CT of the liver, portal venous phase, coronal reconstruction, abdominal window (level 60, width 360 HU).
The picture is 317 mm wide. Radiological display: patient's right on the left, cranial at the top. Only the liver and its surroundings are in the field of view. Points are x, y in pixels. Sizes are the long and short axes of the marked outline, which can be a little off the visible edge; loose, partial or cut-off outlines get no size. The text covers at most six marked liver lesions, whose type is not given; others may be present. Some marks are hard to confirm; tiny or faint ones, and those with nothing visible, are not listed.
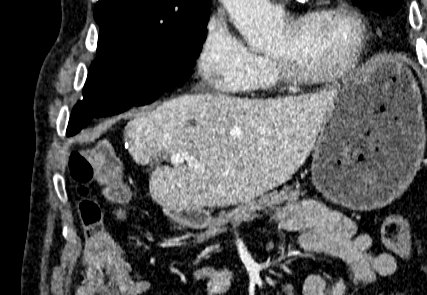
This plane shows a hypoattenuating lesion in the liver, about 0.8 x 0.6 cm. At this size it is too small to characterize. Location on the image: (191, 123).